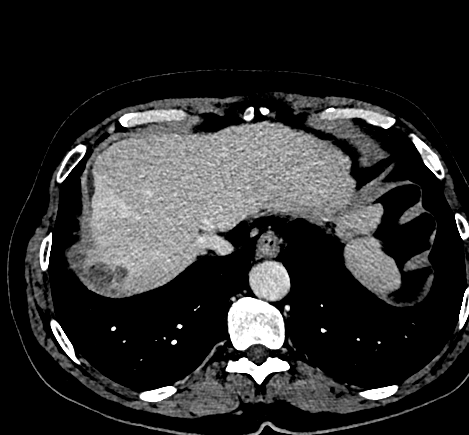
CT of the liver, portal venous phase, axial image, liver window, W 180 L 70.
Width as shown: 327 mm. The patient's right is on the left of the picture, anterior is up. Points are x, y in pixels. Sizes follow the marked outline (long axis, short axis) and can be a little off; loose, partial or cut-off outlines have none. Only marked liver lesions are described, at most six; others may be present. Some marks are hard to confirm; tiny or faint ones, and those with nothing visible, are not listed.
On this image: This slice shows two marked areas that join into one lesion outside it. (1a) 3.1 x 1.9 cm oval poorly enhancing, hypoattenuating part in the right liver lobe, toward the back, at (101, 276). (1b) 1.2 x 1.1 cm rounded hypoattenuating part in the right liver lobe, at (78, 257). Part 1a is hypoattenuating to the liver parenchyma by about 45 HU (45 versus 90 HU).